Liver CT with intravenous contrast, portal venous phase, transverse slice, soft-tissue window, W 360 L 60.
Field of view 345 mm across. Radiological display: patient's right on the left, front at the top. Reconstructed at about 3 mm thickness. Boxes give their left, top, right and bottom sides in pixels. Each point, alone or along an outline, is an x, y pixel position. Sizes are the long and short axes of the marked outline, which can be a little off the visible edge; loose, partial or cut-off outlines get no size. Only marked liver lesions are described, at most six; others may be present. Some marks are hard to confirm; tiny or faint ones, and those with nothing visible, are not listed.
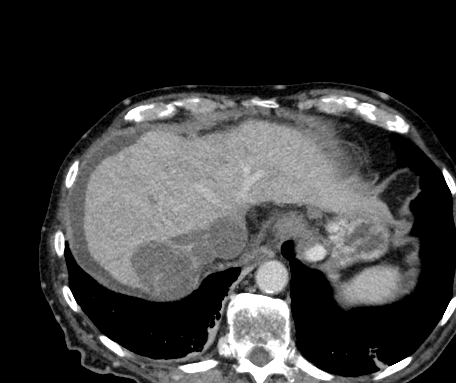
On this image: A hypoattenuating, poorly enhancing mass lesion is seen mainly in the right lobe, subcapsular; it measures about 9.2 x 4.4 cm overall on this slice. It measures about 45 HU against about 100 HU in the liver around it. It could be a cluster of lesions or two adjacent lesions that have merged. Its edge follows (224, 214) (239, 217) (245, 225) (245, 239) (237, 253) (225, 257) (216, 254) (207, 260) (195, 257) (192, 282) (188, 289) (180, 294) (166, 294) (140, 281) (131, 263) (131, 257) (139, 245) (151, 241) (160, 243) (177, 241) (180, 233) (210, 227) (219, 216).
Impression: Hypoattenuating, poorly enhancing mass lesion, 9.2 cm, mainly in the right lobe.